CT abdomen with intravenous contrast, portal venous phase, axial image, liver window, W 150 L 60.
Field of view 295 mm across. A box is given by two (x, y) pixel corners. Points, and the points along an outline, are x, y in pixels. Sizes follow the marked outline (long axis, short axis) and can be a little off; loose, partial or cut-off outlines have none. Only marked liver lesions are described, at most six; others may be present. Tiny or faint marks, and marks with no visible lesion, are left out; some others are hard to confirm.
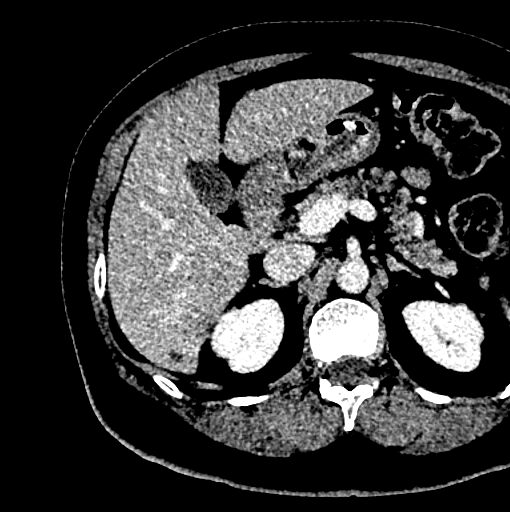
{"findings": "A hypoattenuating lesion is seen in the right hepatic lobe; it measures about 8 by 6 mm on this slice.", "position": "Its bounding box is (169, 351)-(182, 361).", "impression": "Hypoattenuating lesion in the right hepatic lobe, 8 mm on this slice."}